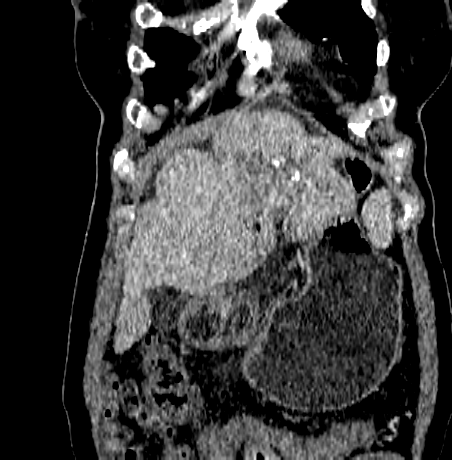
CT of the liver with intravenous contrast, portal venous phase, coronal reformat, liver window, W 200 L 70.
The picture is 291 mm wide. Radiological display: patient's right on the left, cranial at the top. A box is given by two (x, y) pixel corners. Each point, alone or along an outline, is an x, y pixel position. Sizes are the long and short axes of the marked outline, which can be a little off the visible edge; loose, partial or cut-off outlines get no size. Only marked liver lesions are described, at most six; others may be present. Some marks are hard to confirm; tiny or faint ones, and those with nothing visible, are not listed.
This plane shows at least two marked areas that join into one lesion outside it. (1a) Large hypoattenuating part, in the left lobe, at (260, 176). (1b) Hypoattenuating part, in the left lobe, at (300, 188). Part 1a is hypoattenuating to the liver parenchyma by about 20 HU (70 versus 90 HU). It is partially enhancing, ranging from about 35 to 105 HU. It may consist of adjoining lesions.